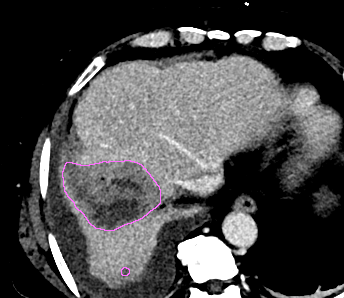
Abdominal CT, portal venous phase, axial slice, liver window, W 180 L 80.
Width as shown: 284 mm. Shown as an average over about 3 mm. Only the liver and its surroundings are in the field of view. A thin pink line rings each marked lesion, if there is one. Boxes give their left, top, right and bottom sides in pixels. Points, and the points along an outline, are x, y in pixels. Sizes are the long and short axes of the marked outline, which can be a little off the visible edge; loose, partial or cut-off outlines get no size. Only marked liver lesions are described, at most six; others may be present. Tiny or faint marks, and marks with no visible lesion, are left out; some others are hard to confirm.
Description: Two focal liver lesions are marked on this slice. (1) 83 by 60 mm ovoid hypoattenuating mass lesion mainly in the right lobe, at (112, 194). (2) Hypoattenuating focal lesion, 6 mm, in the right hepatic lobe, posteriorly, at (125, 271). Lesion 2 is too small to characterize. Lesion 1 is hypoattenuating to the liver parenchyma by about 40 HU (60 versus 100 HU). It enhances only in part, measuring from about 25 to 85 HU.
Conclusion: Two liver lesions in the right lobe, the largest 8.3 cm on this slice.